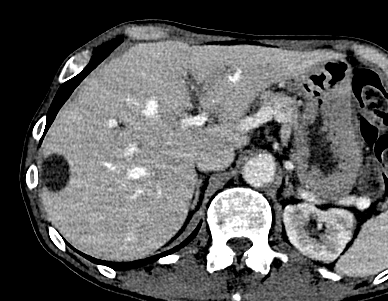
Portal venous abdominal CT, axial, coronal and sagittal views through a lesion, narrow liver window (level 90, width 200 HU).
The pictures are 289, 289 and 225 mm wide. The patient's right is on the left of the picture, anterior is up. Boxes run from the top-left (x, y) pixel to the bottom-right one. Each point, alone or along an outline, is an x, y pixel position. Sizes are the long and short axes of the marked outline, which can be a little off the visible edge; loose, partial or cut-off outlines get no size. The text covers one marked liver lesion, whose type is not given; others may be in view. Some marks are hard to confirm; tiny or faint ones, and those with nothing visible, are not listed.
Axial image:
A hypoattenuating lesion is seen in the right liver lobe; it measures about 27 by 22 mm on this slice. It is hypoattenuating to the liver parenchyma by about 95 HU (15 versus 110 HU). It is well circumscribed. Outline: 51,155 61,156 68,166 67,181 65,185 58,190 49,189 42,183 40,178 42,162 44,159.
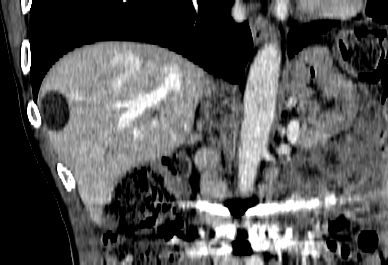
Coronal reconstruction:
32 by 21 mm. Outline: 46,90 60,90 60,93 66,101 68,107 68,120 65,126 61,127 61,130 48,130 48,127 44,126 41,113 41,101 45,96.
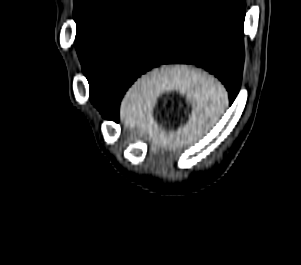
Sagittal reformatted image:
32 by 26 mm. Outline: 165,90 179,90 179,93 183,94 190,107 187,120 182,126 178,126 177,130 164,130 164,127 159,126 156,120 154,113 155,107 159,97 165,93.
Summary: The lesion is 2.2 x 2.8 x 3.0 cm in extent (transverse x anteroposterior x craniocaudal), about 9.2 mL.